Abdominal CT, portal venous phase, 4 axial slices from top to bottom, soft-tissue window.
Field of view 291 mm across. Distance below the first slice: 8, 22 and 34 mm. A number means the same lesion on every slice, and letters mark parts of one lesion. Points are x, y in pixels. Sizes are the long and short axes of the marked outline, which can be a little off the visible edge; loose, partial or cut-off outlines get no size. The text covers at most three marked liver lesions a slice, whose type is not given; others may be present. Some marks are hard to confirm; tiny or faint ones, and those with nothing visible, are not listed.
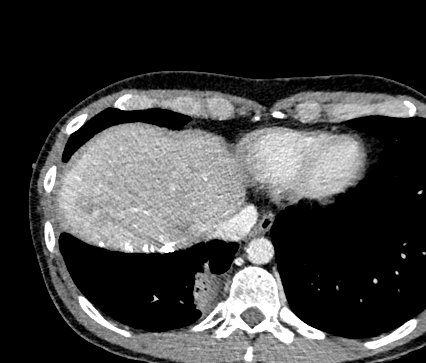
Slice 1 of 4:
(1) There is a hypoattenuating lesion in the right hepatic lobe, posteriorly. Its attenuation is about 85 HU; the adjacent liver is about 115 HU. Location on the image: (178, 230).
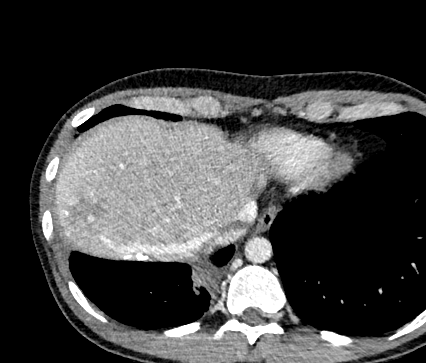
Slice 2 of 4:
(2) There is a hypoattenuating lesion in the right liver lobe. It measures about 90 HU against about 120 HU in the liver around it. Location on the image: (82, 211).
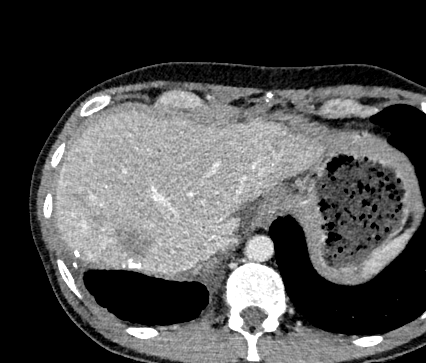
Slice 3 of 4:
(3) There is an ovoid hypoattenuating focal lesion in the right lobe, toward the back, measuring about 28 by 19 mm. Its attenuation is about 70 HU; the adjacent liver is about 115 HU.
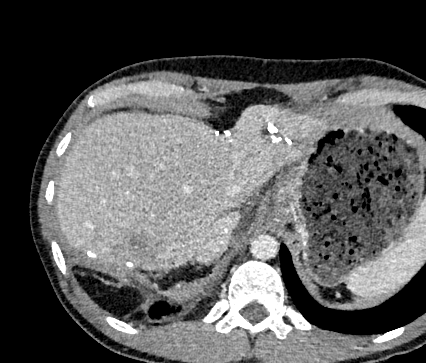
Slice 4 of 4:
(3) This slice shows a hypoattenuating focal lesion in the right liver lobe, posteriorly. It measures about 70 HU against about 105 HU in the liver around it. It lies at (136, 242).
Conclusion: Three marked liver lesions are seen on these slices in the right lobe.